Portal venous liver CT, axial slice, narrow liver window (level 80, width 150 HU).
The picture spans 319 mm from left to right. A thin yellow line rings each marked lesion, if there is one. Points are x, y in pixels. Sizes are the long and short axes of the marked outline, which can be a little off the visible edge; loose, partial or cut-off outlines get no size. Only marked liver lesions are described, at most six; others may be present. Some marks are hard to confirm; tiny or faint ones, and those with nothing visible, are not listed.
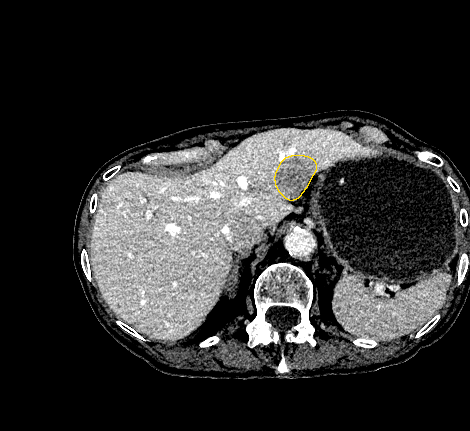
On this image: There is an ovoid hypoattenuating lesion in the liver, measuring about 3.1 x 2.3 cm. It is hypoattenuating to the liver parenchyma by about 25 HU (85 versus 110 HU).
IMPRESSION: Ovoid hypoattenuating lesion, 3.1 cm, in the liver.